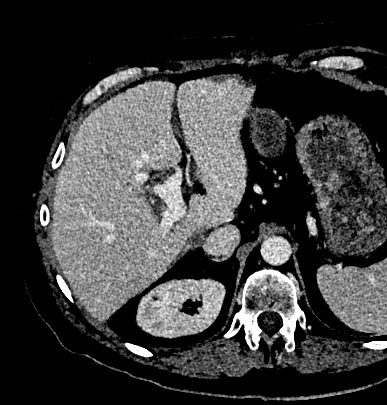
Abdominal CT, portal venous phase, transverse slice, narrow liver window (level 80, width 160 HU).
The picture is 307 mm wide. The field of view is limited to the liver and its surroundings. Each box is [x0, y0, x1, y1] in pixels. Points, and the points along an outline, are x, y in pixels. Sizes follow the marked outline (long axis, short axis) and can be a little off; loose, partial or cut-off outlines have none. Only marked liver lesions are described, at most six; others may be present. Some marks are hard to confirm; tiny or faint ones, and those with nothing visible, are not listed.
Findings: No liver lesion is outlined on this slice. Liver attenuation is about 95 HU.